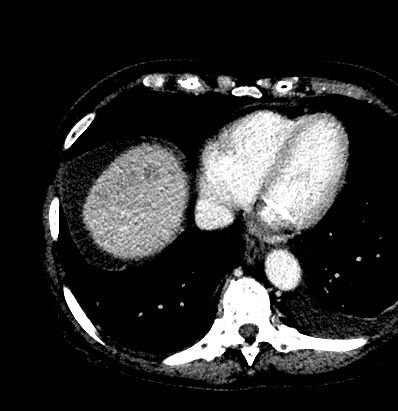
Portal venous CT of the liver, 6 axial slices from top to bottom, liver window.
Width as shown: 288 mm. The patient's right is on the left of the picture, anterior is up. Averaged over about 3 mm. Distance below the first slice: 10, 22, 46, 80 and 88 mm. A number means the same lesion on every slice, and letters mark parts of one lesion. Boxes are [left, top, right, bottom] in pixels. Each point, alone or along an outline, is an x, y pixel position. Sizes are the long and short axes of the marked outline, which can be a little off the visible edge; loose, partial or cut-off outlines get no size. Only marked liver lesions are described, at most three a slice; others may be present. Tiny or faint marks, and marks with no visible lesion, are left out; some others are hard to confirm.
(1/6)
(1) This slice shows a rounded hypoattenuating lesion in the liver, about 13 x 12 mm. It measures about 80 HU against about 100 HU in the liver around it. Its bounding box is [144, 165, 159, 181].
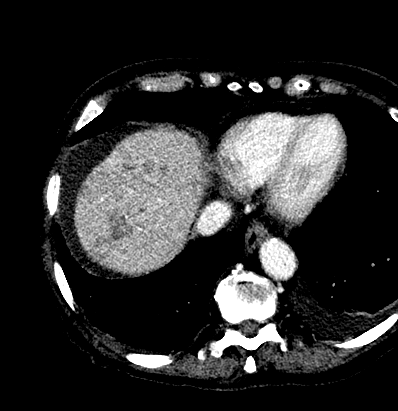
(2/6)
This slice shows at least two marked liver lesions. (2) Round hypoattenuating lesion, 21 x 18 mm, in the right hepatic lobe, within [107, 214, 131, 240]. (3) Hypoattenuating focal lesion in the liver, at (163, 169). Lesion 2's attenuation is about 75 HU; the adjacent liver is about 100 HU.
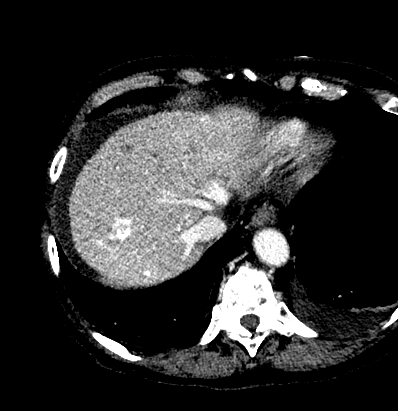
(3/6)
This slice shows two marked liver lesions. (2) Hyperattenuating lesion, 20 x 17 mm, in the right liver lobe, within [108, 215, 131, 241]. (4) 4 mm hypoattenuating focal lesion in the right lobe, anteriorly, within [125, 145, 130, 150]. At this size, lesion 4 is too small to characterize. Lesion 2 is hyperattenuating to the liver parenchyma by about 40 HU (145 versus 105 HU).
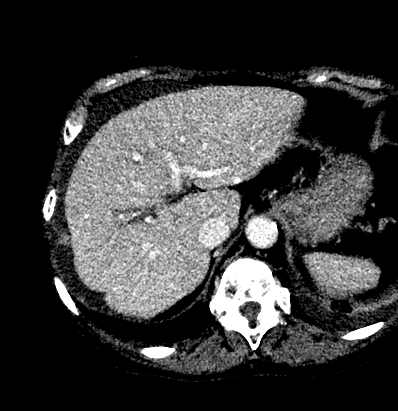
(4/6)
No liver lesion is outlined on this slice. Liver attenuation is about 100 HU.
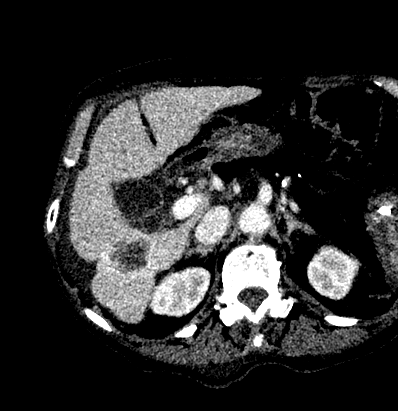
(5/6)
(5) A poorly enhancing, hypoattenuating lesion is seen in the right hepatic lobe; it measures about 28 x 23 mm on this slice. Its attenuation is about 50 HU; the adjacent liver is about 110 HU. Position: [111, 240, 148, 271].
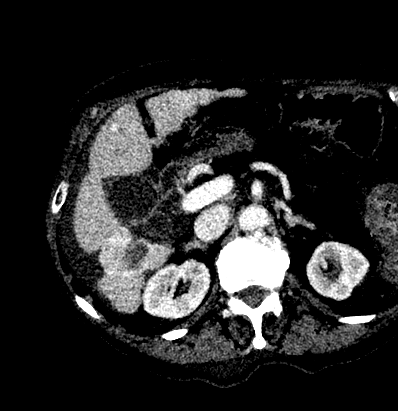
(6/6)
(5) This slice shows a hypoattenuating, poorly enhancing lesion in the right hepatic lobe, about 22 x 17 mm. It is hypoattenuating to the liver parenchyma by about 60 HU (55 versus 115 HU). It lies within [120, 243, 147, 268].
IMPRESSION: Five marked liver lesions are seen on these slices. The largest spans 27 mm transverse, 23 mm anteroposterior and 25 mm craniocaudal, volume about 8.1 mL.